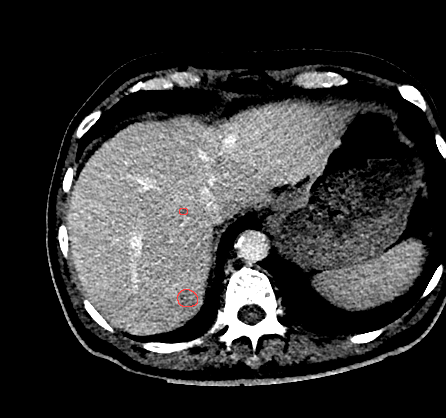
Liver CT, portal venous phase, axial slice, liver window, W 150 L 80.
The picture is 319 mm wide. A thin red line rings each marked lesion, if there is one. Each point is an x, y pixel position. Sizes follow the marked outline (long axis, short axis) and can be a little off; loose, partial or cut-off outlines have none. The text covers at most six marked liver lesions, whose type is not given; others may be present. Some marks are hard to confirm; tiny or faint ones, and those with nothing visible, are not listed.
This slice shows two marked liver lesions. (1) Rounded hypoattenuating focal lesion, 14 x 12 mm, in the right liver lobe, posteriorly, at (186, 298). (2) 5 mm hypoattenuating lesion in the right lobe, at (183, 211). Lesion 2 is too small to characterize. Lesion 1 measures about 75 HU against about 95 HU in the liver around it.